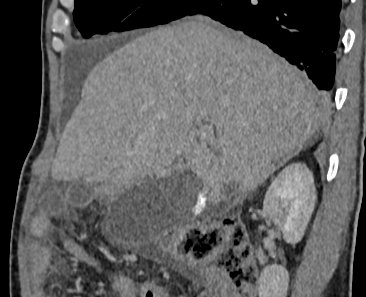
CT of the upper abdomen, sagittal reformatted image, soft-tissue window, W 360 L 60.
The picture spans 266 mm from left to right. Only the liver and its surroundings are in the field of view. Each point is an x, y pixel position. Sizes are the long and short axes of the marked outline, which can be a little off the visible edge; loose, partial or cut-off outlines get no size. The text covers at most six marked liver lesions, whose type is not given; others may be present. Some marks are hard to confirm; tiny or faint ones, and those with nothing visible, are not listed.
{"findings": "A round hypoattenuating lesion is seen in the right lobe; it measures about 1.8 x 1.7 cm on this plane.", "appearance": "It is hypoattenuating to the liver parenchyma by about 45 HU (30 versus 75 HU).", "impression": "Round hypoattenuating lesion in the right lobe, 1.8 cm on this plane."}